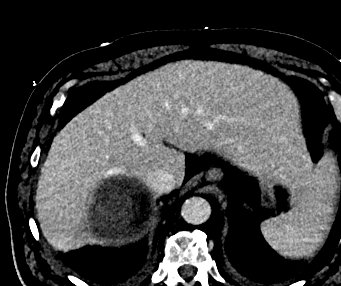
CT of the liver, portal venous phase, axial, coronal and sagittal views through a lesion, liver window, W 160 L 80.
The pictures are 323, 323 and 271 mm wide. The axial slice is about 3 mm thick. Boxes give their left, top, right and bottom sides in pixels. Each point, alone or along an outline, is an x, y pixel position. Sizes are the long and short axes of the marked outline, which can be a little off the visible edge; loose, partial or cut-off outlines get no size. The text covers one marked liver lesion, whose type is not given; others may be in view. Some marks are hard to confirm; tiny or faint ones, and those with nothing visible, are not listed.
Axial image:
A hypoattenuating mass is seen mainly in the right lobe; it measures about 75 by 66 mm on this slice. It is hypoattenuating to the liver parenchyma by about 60 HU (30 versus 90 HU). Outline: (119, 175) (128, 177) (135, 177) (140, 180) (151, 191) (154, 199) (154, 214) (152, 218) (151, 228) (144, 235) (136, 240) (130, 242) (109, 244) (102, 240) (95, 238) (89, 233) (84, 231) (83, 227) (86, 216) (86, 211) (91, 199) (92, 191) (102, 180) (109, 177).
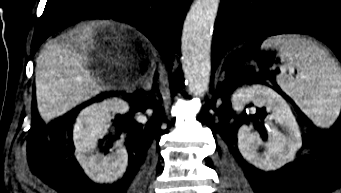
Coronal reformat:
70 by 63 mm. Its outline runs through (111, 22) (122, 23) (133, 27) (152, 46) (154, 52) (154, 57) (152, 60) (151, 73) (145, 81) (140, 83) (139, 85) (135, 87) (128, 89) (114, 89) (100, 86) (91, 76) (90, 72) (86, 67) (86, 53) (90, 52) (90, 43) (95, 27) (100, 24).
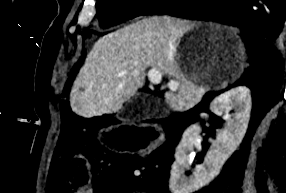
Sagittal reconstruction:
66 by 64 mm. Its edge follows (204, 22) (218, 23) (230, 27) (231, 29) (234, 30) (237, 33) (240, 40) (243, 53) (243, 66) (239, 75) (231, 82) (226, 83) (225, 85) (215, 89) (208, 89) (195, 85) (181, 71) (175, 57) (177, 45) (180, 38) (186, 32) (190, 30) (192, 27).
Conclusion: The lesion has a longest axial diameter of 75 mm over all slices, spans 64 mm from top to bottom and holds about 150 mL.